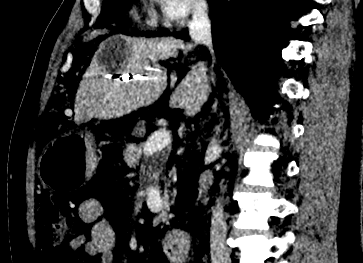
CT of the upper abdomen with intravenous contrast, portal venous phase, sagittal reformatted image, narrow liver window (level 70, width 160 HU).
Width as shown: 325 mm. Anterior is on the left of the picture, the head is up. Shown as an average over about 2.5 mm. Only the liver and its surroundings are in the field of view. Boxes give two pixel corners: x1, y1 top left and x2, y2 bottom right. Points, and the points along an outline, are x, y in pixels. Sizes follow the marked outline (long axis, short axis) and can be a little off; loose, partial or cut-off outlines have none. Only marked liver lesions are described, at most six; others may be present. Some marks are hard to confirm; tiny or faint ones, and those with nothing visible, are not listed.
{"findings": "Hypoattenuating, poorly enhancing mass lesion in the liver, subcapsular, about 3.6 x 2.9 cm.", "appearance": "It measures about 35 HU against about 85 HU in the liver around it.", "position": "x1=97 y1=37 x2=129 y2=72.", "impression": "Hypoattenuating, poorly enhancing mass lesion in the liver, up to 3.6 cm here."}